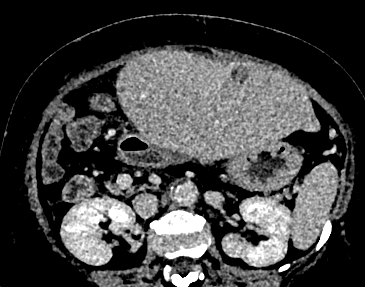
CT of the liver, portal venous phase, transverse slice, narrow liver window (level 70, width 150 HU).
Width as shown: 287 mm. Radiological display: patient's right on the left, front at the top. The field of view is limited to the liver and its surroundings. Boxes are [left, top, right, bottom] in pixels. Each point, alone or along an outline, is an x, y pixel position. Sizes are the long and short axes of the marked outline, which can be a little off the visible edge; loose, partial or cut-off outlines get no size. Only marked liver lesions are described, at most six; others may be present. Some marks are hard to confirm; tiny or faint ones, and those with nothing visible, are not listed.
Findings: This slice shows a hypoattenuating focal lesion in the liver, about 1.4 x 1.2 cm. It is hypoattenuating to the liver parenchyma by about 20 HU (60 versus 80 HU). Its outline runs through 238,66 242,66 247,70 247,76 242,81 234,79 231,74 232,70.
Summary: Hypoattenuating focal lesion, 1.4 cm, in the liver.